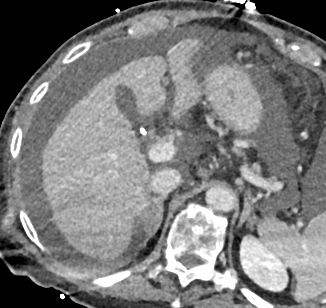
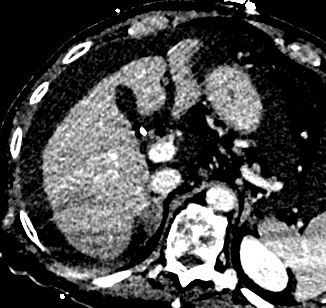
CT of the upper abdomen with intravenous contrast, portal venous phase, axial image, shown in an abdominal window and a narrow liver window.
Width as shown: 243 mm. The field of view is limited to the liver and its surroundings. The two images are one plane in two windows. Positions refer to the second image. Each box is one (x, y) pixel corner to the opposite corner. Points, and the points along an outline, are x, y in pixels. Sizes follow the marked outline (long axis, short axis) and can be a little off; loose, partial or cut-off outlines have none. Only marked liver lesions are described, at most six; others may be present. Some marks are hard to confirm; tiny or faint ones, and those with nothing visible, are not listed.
Findings: Faintly hypoattenuating lesion in the right lobe. Its attenuation is about 100 HU; the adjacent liver is about 115 HU. It lies at (74, 196).
Conclusion: Faintly hypoattenuating lesion in the right lobe on this slice.